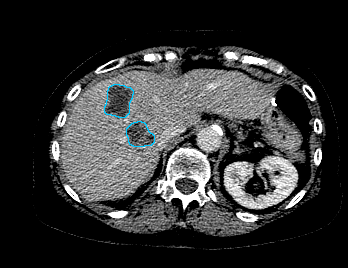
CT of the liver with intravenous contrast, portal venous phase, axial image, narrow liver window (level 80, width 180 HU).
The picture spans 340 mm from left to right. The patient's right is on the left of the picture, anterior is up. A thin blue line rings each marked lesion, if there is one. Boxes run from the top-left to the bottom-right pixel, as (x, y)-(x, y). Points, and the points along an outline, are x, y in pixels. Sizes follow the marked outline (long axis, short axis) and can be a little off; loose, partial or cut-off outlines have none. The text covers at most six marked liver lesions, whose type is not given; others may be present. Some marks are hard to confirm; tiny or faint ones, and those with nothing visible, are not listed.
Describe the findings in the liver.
This slice shows two marked liver lesions. (1) Hypoattenuating lesion, 33 x 29 mm, mainly in the right lobe, at (119, 97). (2) Poorly enhancing, hypoattenuating focal lesion, 28 x 24 mm, mostly in the right hepatic lobe, at (138, 134).
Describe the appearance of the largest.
Lesion 1 measures about 35 HU against about 95 HU in the liver around it. Its margin is well defined.